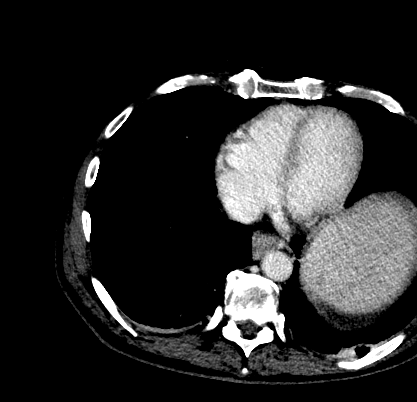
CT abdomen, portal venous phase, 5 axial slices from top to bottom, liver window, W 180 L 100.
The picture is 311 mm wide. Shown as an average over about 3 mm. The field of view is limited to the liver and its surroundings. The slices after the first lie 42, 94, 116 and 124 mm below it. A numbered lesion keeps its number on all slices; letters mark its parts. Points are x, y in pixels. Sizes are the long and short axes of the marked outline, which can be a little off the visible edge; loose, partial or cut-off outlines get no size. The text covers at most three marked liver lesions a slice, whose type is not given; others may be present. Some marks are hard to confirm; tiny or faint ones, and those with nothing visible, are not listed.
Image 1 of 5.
No liver lesion is outlined on this slice.
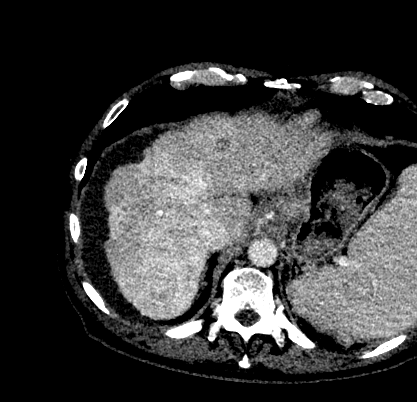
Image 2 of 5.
(1) A rounded hypoattenuating lesion is seen in the left lobe; it measures about 10 by 9 mm on this slice. It is hypoattenuating to the liver parenchyma by about 25 HU (95 versus 120 HU). It lies at (223, 144).
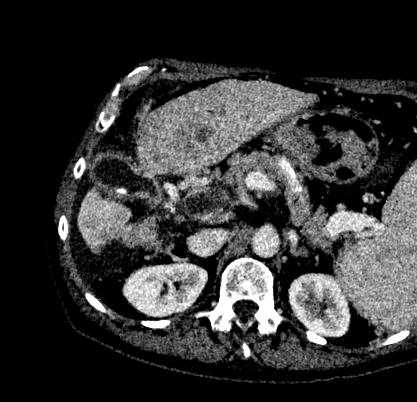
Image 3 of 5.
(2) This slice shows a hypoattenuating lesion in the liver. It is hypoattenuating to the liver parenchyma by about 20 HU (90 versus 110 HU). It lies at (188, 140).
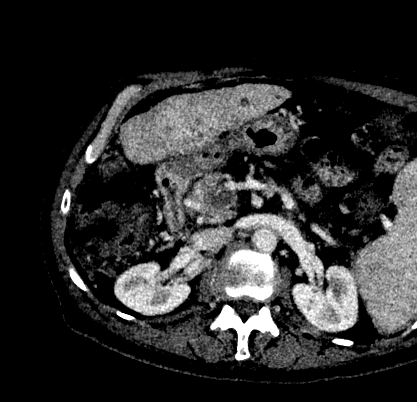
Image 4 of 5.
(3) A hypoattenuating lesion is seen in the left hepatic lobe; it measures about 7 mm on this slice. It is too small to characterize. Location on the image: (244, 101).
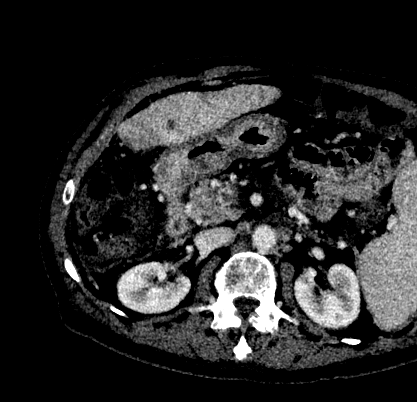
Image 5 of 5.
(4) Hypoattenuating focal lesion in the liver, about 6 mm. At this size it is too small to characterize. Location on the image: (171, 124).
Summary: These slices show four marked liver lesions.